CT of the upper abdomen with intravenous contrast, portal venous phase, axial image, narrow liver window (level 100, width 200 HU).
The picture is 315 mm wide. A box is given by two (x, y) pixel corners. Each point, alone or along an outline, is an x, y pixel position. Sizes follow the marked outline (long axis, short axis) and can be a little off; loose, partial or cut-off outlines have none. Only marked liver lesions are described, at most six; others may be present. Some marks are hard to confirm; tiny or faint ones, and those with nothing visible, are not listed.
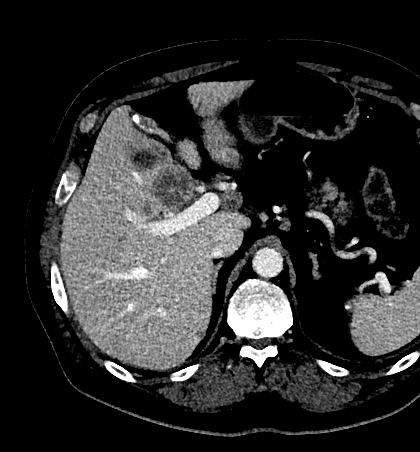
One marked liver lesion appears as three separate parts on this slice. (1a) 34 by 32 mm hypoattenuating part in the liver, outline (164, 168) (183, 170) (190, 176) (193, 181) (193, 190) (188, 201) (183, 207) (179, 209) (172, 209) (163, 205) (150, 191) (150, 186) (154, 178) (158, 172). (1b) 30 by 21 mm ovoid hypoattenuating part in the liver, outline (152, 143) (159, 145) (166, 152) (166, 158) (162, 163) (152, 169) (144, 171) (136, 170) (128, 156) (129, 147) (131, 145) (149, 145). (1c) 8 mm hypoattenuating part in the right lobe, outline (146, 204) (149, 204) (151, 207) (151, 211) (149, 213) (143, 211) (143, 207). Part 1a's attenuation is about 65 HU; the adjacent liver is about 110 HU.